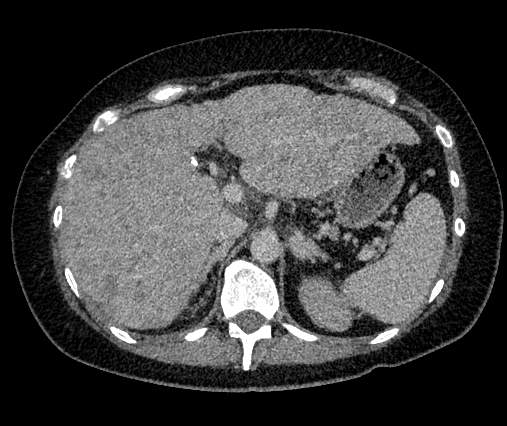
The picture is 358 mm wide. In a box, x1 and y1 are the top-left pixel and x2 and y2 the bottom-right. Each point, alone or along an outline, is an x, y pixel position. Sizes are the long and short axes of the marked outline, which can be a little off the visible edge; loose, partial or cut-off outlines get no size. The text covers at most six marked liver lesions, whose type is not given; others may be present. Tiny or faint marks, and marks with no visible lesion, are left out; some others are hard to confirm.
Abdominal CT, transverse slice, abdominal window (level 60, width 360 HU).
At least two marked liver lesions are seen on this slice. (1) 1.7 x 1.1 cm oval hypoattenuating focal lesion in the right lobe, posteriorly, outline 110,275 117,278 119,289 114,296 108,299 104,293 104,284 105,279. (2) Hypoattenuating lesion, 0.7 cm, in the right lobe, posteriorly, outline 137,292 141,293 143,296 139,300 134,297 135,293. Lesion 2 is too small to characterize. Lesion 1 measures about 50 HU against about 80 HU in the liver around it.